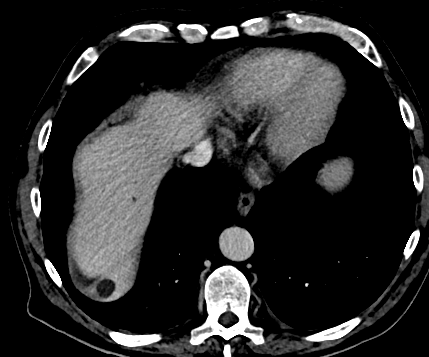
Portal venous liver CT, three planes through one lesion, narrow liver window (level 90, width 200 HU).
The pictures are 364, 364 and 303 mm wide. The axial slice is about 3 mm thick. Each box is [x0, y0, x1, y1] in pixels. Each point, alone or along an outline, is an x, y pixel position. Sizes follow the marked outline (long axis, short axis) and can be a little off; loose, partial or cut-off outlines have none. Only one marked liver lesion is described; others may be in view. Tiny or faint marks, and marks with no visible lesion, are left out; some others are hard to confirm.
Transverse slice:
This slice shows a rounded hypoattenuating lesion in the right lobe, toward the back, about 17 x 16 mm. It measures about 10 HU against about 105 HU in the liver around it. It is well circumscribed. Location on the image: [96, 279, 114, 297].
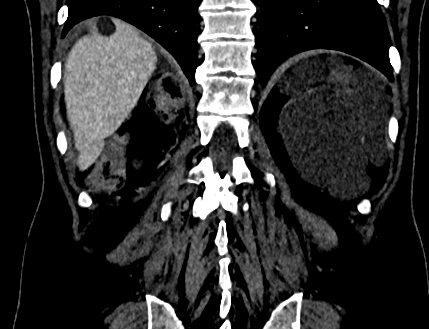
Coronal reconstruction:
18 x 15 mm. Location on the image: [96, 17, 115, 36].
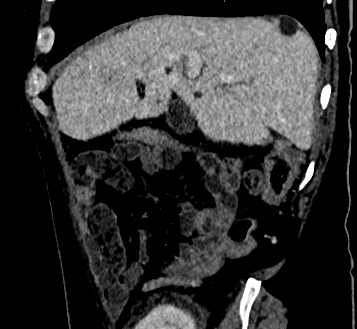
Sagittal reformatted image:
18 x 17 mm. Location on the image: [279, 17, 297, 36].
Conclusion: The lesion is 1.7 x 1.6 x 1.7 cm in extent (transverse x anteroposterior x craniocaudal), about 2.4 mL.